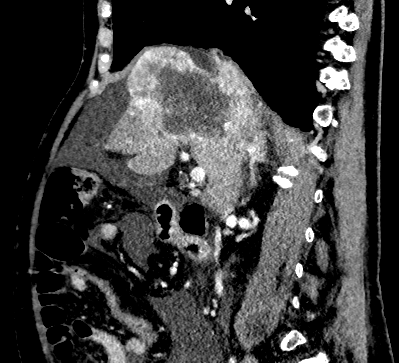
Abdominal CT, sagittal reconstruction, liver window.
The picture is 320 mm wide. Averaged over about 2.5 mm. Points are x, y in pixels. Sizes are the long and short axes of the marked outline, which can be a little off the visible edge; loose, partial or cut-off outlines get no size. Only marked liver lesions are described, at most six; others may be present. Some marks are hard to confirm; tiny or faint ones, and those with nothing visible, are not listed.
Description: A large lobulated hypoattenuating mass lesion is seen mostly in the left hepatic lobe. Its attenuation is about 35 HU; the adjacent liver is about 75 HU. Its attenuation is heterogeneous, from about 10 to 105 HU. It may consist of adjoining lesions. Position: (191, 101).
Impression: Large lobulated hypoattenuating mass lesion mostly in the left hepatic lobe on this plane.